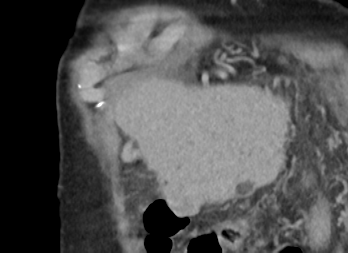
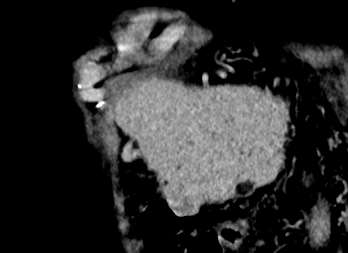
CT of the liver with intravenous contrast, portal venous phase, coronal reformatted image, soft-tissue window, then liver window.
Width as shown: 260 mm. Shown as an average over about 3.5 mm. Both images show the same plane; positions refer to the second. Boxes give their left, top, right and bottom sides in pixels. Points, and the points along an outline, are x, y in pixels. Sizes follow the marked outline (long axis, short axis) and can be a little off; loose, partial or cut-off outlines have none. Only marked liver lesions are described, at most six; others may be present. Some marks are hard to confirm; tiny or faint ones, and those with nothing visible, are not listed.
Description: An ovoid hypoattenuating lesion is seen in the left liver lobe; it measures about 15 x 9 mm on this plane. Its attenuation is about 15 HU; the adjacent liver is about 95 HU. Its margin is well defined. Its outline runs through (243, 180) (250, 180) (252, 182) (252, 185) (246, 191) (246, 193) (236, 194) (236, 186).
IMPRESSION: Ovoid hypoattenuating lesion in the left liver lobe, up to 1.5 cm here.